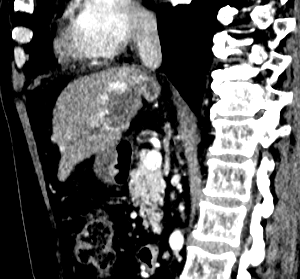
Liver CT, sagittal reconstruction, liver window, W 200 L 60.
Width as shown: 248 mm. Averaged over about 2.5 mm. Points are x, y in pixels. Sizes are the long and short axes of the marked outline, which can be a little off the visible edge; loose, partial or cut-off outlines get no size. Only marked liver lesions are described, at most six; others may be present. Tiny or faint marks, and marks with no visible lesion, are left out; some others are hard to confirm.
- Findings: A lobulated hypoattenuating lesion is seen mainly in the left lobe, subcapsular.
- Appearance: It measures about 45 HU against about 80 HU in the liver around it. It may consist of adjoining lesions.
- Position: (120, 107).
- Impression: Lobulated hypoattenuating lesion mainly in the left lobe on this plane.